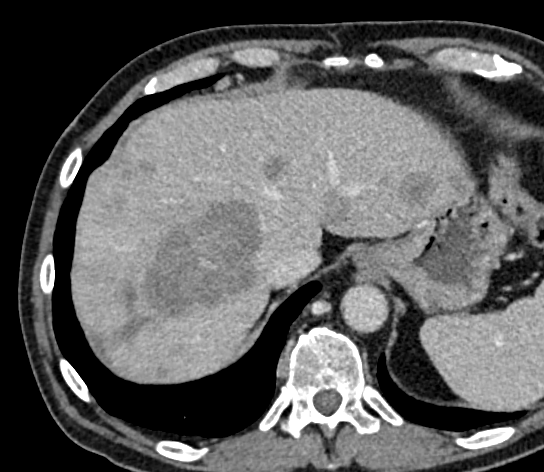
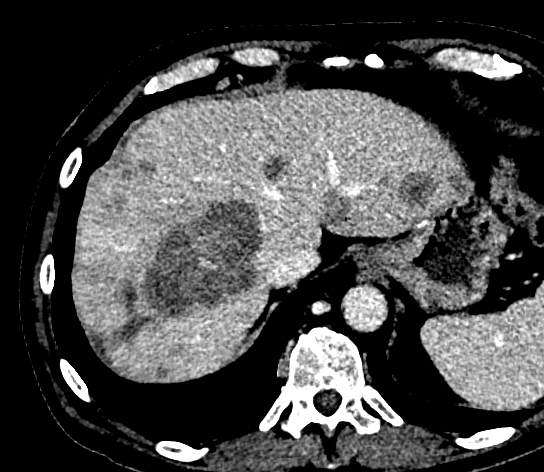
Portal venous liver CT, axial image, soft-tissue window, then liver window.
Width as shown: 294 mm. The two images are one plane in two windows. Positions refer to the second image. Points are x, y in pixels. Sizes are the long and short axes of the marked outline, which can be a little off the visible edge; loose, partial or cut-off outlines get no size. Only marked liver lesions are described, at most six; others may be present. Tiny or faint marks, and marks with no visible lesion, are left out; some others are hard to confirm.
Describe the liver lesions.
There are at least seven marked areas on this slice; they are parts of at least six liver lesions. (1a) Hypoattenuating, poorly enhancing part, 8.7 x 5.0 cm, mainly in the right lobe, at (200, 263). (2) 2.1 x 2.0 cm round hypoattenuating focal lesion in the left hepatic lobe, at (417, 189). (3) 2.0 x 1.7 cm hypoattenuating lesion mainly in the left lobe, at (338, 209). (4) 1.4 x 1.2 cm rounded hypoattenuating, poorly enhancing lesion in the left lobe, at (274, 168). (5) Hypoattenuating lesion, in the right liver lobe, at (145, 167). It is larger on the slices below. (1b) Hypoattenuating part, in the right liver lobe, toward the back, at (131, 330).
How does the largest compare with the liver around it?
Part 1a is hypoattenuating to the liver parenchyma by about 40 HU (60 versus 100 HU).